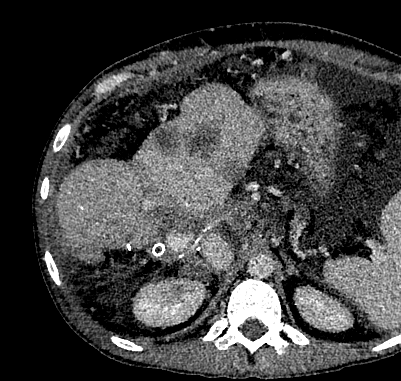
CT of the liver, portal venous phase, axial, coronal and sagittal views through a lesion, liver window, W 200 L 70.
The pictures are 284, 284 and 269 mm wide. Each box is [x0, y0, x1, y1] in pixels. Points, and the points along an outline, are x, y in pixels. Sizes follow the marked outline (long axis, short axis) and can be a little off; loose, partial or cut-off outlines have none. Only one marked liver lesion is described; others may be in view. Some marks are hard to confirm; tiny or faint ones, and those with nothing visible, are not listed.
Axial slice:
There is a hypoattenuating, poorly enhancing lesion in the liver, measuring about 4.9 x 2.5 cm. It is hypoattenuating to the liver parenchyma by about 35 HU (45 versus 80 HU). Position: [151, 124, 219, 158].
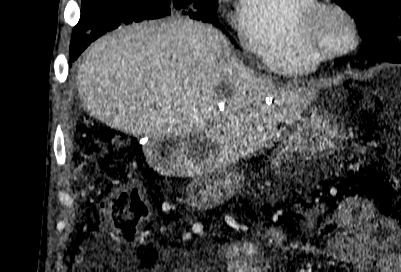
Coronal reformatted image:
5.0 x 2.7 cm. Position: [151, 130, 219, 169].
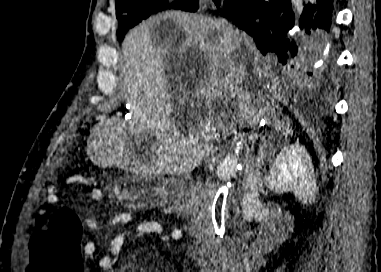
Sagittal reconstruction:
2.8 x 2.5 cm. Location on the image: [124, 130, 157, 164].
IMPRESSION: The lesion spans 49 mm transverse, 25 mm anteroposterior and 28 mm craniocaudal, volume about 17 mL.